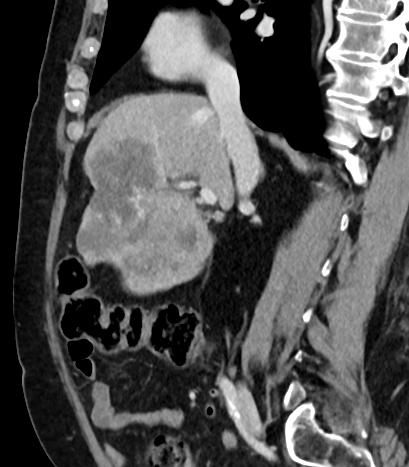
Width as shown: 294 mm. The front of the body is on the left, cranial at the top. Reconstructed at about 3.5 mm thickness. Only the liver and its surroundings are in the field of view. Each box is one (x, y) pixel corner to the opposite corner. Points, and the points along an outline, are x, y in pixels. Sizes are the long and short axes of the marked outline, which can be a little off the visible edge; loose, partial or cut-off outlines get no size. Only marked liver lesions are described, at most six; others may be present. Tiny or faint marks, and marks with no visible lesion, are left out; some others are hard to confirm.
CT of the upper abdomen, portal venous phase, sagittal reformat, abdominal window (level 50, width 350 HU).
Description: There is a large lobulated hypoattenuating mass lesion mainly in the left lobe, abutting the liver capsule. Its attenuation is about 60 HU; the adjacent liver is about 95 HU. It is partially enhancing, ranging from about 35 to 95 HU. It could be a cluster of lesions or two adjacent lesions that have merged. It lies at (123, 171).
Impression: Large lobulated hypoattenuating mass lesion mainly in the left lobe.